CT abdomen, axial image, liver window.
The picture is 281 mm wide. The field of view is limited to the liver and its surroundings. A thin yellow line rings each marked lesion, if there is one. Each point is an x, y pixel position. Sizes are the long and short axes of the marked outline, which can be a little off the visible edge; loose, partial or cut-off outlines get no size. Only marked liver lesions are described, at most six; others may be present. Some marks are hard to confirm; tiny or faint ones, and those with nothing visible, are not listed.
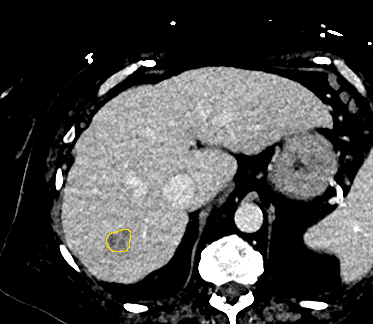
Hypoattenuating lesion in the right lobe, posteriorly, about 19 by 16 mm. Its attenuation is about 65 HU; the adjacent liver is about 90 HU.